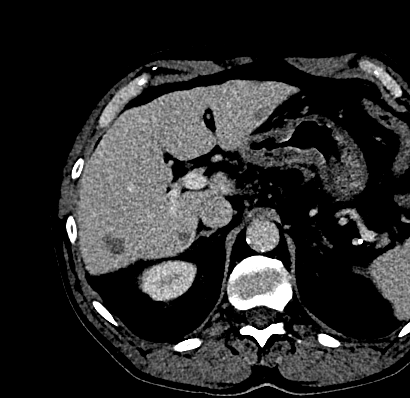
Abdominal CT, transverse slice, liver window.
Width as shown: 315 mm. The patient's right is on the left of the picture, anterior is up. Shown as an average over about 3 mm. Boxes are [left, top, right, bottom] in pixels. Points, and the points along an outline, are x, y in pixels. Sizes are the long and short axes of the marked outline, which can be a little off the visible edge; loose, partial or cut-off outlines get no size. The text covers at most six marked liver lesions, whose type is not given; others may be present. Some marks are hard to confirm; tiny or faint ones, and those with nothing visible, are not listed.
Description: This slice shows at least two marked liver lesions. (1) Ovoid hypoattenuating lesion, 19 by 14 mm, in the right lobe, outline 107,235 111,235 123,240 124,250 122,253 113,254 106,248 104,243 104,237. (2) Hypoattenuating lesion, 9 mm, in the right lobe, outline 181,232 186,232 189,234 189,239 187,241 182,241 179,238 179,233. At this size, lesion 2 is too small to characterize. Lesion 1's attenuation is about 55 HU; the adjacent liver is about 85 HU.
Conclusion: Multiple liver lesions in the right lobe, up to 1.9 cm here.